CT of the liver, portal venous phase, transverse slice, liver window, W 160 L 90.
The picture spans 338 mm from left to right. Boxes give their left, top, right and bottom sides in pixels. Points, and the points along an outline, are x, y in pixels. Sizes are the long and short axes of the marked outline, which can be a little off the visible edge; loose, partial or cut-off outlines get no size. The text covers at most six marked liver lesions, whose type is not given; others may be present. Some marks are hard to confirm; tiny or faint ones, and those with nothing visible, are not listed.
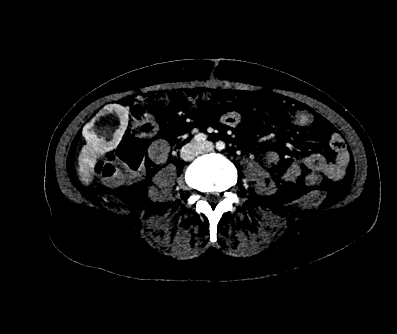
Findings: This slice shows a lesion in the right lobe, toward the front, abutting the liver capsule, about 4.1 x 2.9 cm. It enhances only in part, measuring from about 10 to 125 HU. Its outline runs through (112, 104) (119, 105) (123, 110) (122, 121) (124, 124) (124, 132) (117, 139) (117, 143) (113, 148) (104, 149) (99, 145) (92, 144) (87, 139) (86, 130) (88, 126) (94, 122) (97, 116) (104, 113) (107, 107).
Impression: Lesion, 4.1 cm, in the right lobe.